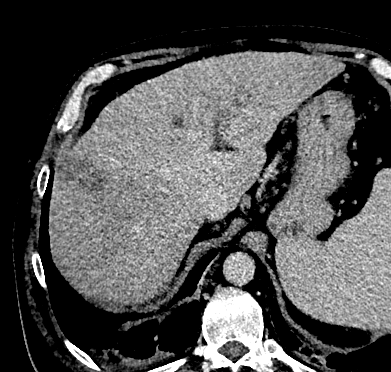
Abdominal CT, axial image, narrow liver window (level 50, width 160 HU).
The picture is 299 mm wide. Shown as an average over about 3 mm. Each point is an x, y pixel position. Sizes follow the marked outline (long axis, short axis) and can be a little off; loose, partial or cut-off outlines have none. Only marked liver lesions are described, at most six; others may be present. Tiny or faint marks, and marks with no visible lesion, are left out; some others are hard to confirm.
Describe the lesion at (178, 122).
Hypoattenuating lesion in the left lobe. It is larger on the slices above.
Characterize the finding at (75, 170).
Faintly hypoattenuating lesion in the right liver lobe. It measures about 40 HU against about 55 HU in the liver around it.